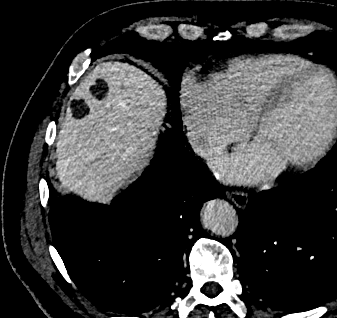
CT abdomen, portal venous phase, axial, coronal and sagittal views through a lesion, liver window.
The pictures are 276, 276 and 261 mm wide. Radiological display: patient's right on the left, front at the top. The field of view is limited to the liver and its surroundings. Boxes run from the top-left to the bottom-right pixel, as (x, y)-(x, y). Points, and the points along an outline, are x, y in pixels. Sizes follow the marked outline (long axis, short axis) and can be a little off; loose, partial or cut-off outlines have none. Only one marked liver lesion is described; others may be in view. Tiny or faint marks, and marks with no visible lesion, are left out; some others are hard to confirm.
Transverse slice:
This slice shows a round hypoattenuating lesion in the right hepatic lobe, toward the front, about 17 x 16 mm. Its attenuation is about 15 HU; the adjacent liver is about 125 HU. Its margin is well defined. Position: (70, 99)-(88, 118).
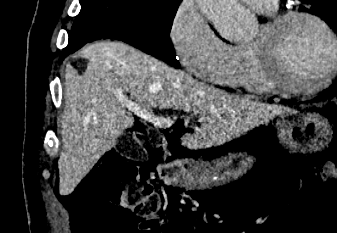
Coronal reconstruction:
16 x 13 mm. Location on the image: (70, 56)-(87, 75).
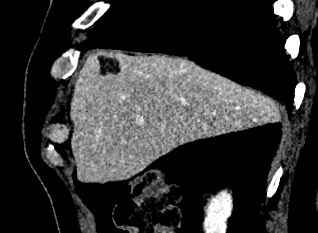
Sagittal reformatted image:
21 x 17 mm. It lies within (99, 56)-(119, 75).
Summary: The lesion spans 16 mm transverse, 17 mm anteroposterior and 16 mm craniocaudal, volume about 2.1 mL.